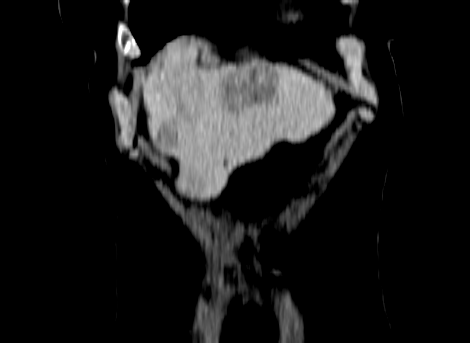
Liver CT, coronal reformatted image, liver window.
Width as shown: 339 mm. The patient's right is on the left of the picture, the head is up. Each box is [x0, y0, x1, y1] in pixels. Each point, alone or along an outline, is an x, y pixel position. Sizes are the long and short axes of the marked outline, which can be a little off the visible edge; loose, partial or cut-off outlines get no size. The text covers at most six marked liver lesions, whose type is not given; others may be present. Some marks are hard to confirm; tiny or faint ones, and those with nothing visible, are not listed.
Findings: There are three marked areas on this plane; they are parts of two liver lesions. (1) Hypoattenuating mass lesion, 48 by 34 mm, in the left hepatic lobe, outline 247,62 267,62 268,66 275,69 277,76 276,100 273,103 261,103 260,107 243,110 242,113 230,113 229,110 223,110 219,103 221,76 226,72 226,69 237,69 238,66 246,66. (2a) Hypoattenuating part, in the liver, at (167, 137). Only its margin lies in this plane. (2b) Faintly hypoattenuating part, in the left lobe, at (195, 186). This plane passes near its edge. Lesion 1 is hypoattenuating to the liver parenchyma by about 35 HU (75 versus 110 HU).
Impression: Multiple liver lesions, up to 4.8 cm here. All are hypoattenuating to the liver.